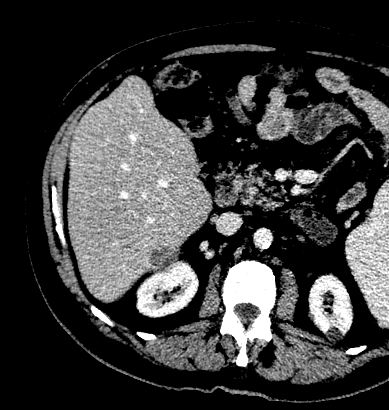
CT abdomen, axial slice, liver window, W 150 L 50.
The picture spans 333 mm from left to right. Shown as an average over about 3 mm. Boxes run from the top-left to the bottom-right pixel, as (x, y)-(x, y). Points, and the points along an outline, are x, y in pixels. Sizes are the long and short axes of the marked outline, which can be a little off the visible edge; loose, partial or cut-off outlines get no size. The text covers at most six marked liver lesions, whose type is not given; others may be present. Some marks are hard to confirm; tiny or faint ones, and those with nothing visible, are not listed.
- Findings: A hypoattenuating lesion is seen in the right hepatic lobe. This slice passes near its lower end.
- Appearance: It measures about 40 HU against about 75 HU in the liver around it.
- Position: It lies at (162, 258).
- Impression: Hypoattenuating lesion in the right hepatic lobe.